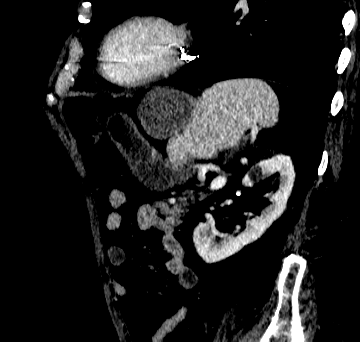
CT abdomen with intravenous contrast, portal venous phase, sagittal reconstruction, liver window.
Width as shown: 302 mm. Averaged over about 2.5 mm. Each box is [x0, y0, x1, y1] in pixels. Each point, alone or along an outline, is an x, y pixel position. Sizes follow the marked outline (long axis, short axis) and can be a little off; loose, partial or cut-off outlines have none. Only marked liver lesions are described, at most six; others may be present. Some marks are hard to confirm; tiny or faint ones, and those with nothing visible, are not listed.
FINDINGS: Mass lesion in the left lobe, about 49 by 41 mm. Its outline runs through 156,88 172,88 191,95 189,101 193,112 190,119 184,122 185,126 177,132 170,132 167,138 155,138 152,132 144,129 146,125 142,124 138,117 137,105 142,104 144,95.
Impression: Mass lesion in the left lobe, up to 4.9 cm here.